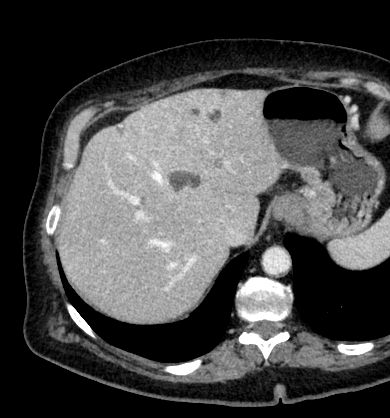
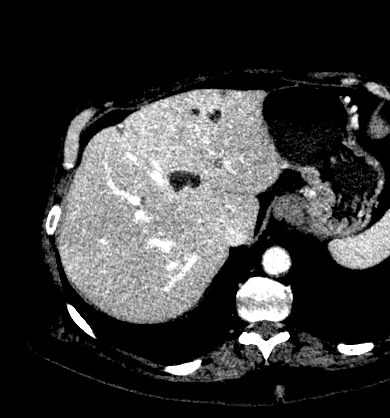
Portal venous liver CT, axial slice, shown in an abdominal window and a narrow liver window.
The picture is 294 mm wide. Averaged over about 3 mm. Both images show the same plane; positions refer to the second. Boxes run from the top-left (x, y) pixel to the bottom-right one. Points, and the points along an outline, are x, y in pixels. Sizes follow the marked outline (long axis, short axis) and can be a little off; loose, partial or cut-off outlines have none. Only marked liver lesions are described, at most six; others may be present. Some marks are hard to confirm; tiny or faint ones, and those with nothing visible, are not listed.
Three focal liver lesions are marked on this slice. (1) 23 x 14 mm oval hypoattenuating lesion in the liver, outline 174,172 185,172 194,174 198,177 199,182 195,186 187,184 179,189 175,189 170,182 170,174. (2) Rounded hypoattenuating lesion, 10 x 8 mm, in the left liver lobe, outline 214,110 218,110 220,112 219,118 215,121 209,118 209,113. (3) Hypoattenuating lesion, 5 mm, in the liver, outline 193,109 197,109 198,113 194,114 192,111. At this size, lesion 3 is too small to characterize. Lesion 1's attenuation is about 25 HU; the adjacent liver is about 120 HU. It is well circumscribed.